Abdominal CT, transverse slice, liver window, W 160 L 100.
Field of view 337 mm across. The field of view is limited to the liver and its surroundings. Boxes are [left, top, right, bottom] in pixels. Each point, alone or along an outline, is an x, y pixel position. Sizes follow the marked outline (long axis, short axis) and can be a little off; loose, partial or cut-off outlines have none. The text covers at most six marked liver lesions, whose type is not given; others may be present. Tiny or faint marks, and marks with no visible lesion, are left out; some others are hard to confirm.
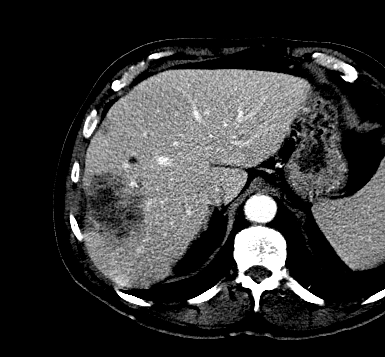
FINDINGS: At least two marked liver lesions are seen on this slice. (1) Round hypoattenuating lesion, 62 x 54 mm, in the right hepatic lobe, outline 104,173 110,173 120,178 126,188 130,192 137,194 141,199 140,208 143,216 142,221 135,230 127,237 122,239 117,239 111,234 101,232 94,227 90,228 86,226 86,216 84,212 85,190 92,176. (2) Hypoattenuating lesion, 7 mm, in the right lobe, outline 132,157 136,159 136,161 133,163 129,161 130,158. Lesion 2 is too small to characterize. Lesion 1 measures about 65 HU against about 105 HU in the liver around it.
IMPRESSION: Multiple liver lesions in the right lobe, up to 6.2 cm here.